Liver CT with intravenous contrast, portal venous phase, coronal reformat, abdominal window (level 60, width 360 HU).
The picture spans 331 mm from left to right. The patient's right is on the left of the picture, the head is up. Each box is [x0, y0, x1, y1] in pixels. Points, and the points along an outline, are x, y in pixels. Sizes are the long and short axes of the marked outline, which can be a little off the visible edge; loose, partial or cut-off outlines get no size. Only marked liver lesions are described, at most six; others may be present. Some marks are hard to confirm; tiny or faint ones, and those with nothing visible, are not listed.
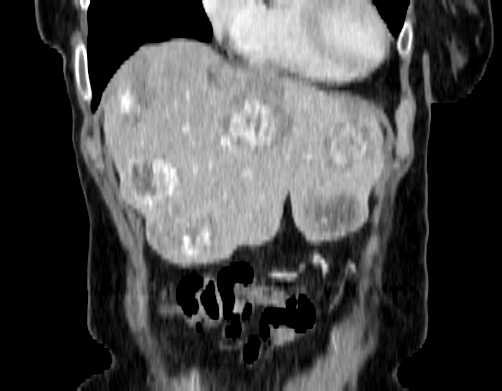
Findings: Five focal liver lesions are marked on this plane. (1) Large lesion with heterogeneous enhancement in the left lobe, at (258, 117). (2) Large heterogeneously enhancing mass lesion in the liver, at (176, 233). (3) Heterogeneously enhancing mass lesion in the left lobe, subcapsular, at (353, 143). (4) Hypoattenuating mass lesion, 4.0 x 3.2 cm, in the left lobe, within [303, 191, 361, 235]. (5) Mass with heterogeneous enhancement, 4.6 x 2.9 cm, in the liver, within [111, 55, 153, 122]. Lesion 1's values run from about 80 to 185 HU. Its outline is notched, as when neighboring lesions touch.
Summary: Five liver lesions on this plane.